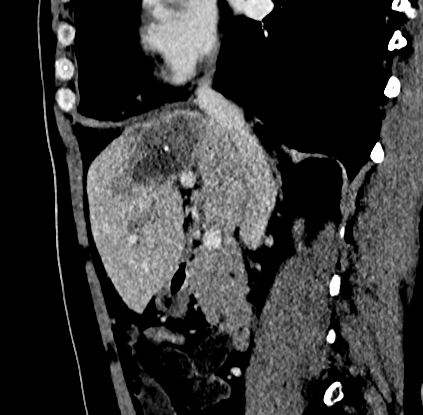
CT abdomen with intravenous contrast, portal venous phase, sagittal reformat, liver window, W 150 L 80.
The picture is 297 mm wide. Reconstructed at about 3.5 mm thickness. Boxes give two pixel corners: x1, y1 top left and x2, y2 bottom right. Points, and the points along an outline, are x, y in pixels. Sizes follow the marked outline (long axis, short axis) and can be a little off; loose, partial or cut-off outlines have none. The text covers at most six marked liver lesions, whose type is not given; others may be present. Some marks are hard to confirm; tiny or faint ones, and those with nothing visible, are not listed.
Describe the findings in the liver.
There is a large lobulated hypoattenuating, poorly enhancing lesion in the liver. This plane passes near its edge.
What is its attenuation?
Its attenuation is about 50 HU; the adjacent liver is about 90 HU. Its outline is notched, as when neighboring lesions touch.
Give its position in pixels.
Position: (164, 150).